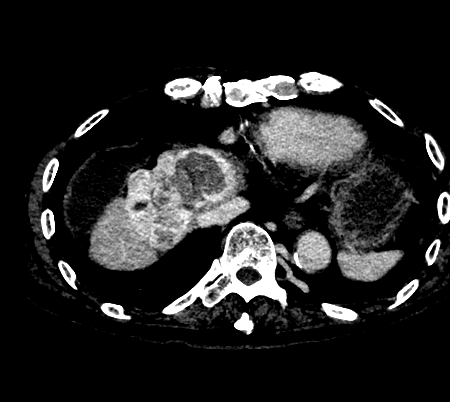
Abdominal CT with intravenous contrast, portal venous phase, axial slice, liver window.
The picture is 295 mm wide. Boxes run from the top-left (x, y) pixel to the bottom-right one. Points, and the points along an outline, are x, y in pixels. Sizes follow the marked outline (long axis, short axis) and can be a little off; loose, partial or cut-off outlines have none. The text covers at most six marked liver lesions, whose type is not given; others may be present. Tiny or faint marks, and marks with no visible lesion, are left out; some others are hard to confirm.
Description: There is a lesion with heterogeneous contrast enhancement mostly in the right hepatic lobe, measuring about 7.8 x 5.0 cm. Its values run from about 70 to 185 HU. It lies within (128, 152) to (236, 250).
Conclusion: Lesion with heterogeneous contrast enhancement mostly in the right hepatic lobe, up to 7.8 cm here.